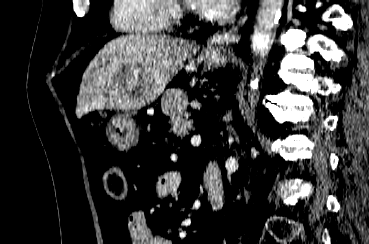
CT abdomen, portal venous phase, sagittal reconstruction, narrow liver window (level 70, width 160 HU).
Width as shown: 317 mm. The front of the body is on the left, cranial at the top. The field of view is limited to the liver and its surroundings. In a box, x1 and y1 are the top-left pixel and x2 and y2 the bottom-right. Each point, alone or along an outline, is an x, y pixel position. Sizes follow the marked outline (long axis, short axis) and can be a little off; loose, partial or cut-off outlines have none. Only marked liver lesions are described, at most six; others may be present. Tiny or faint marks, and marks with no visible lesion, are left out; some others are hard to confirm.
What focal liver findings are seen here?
There is a mildly hypoattenuating mass in the left lobe.
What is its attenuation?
Its attenuation is about 70 HU; the adjacent liver is about 85 HU. It enhances unevenly, from about 40 to 100 HU.
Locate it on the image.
Position: (133, 81).